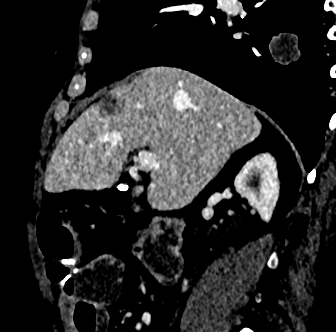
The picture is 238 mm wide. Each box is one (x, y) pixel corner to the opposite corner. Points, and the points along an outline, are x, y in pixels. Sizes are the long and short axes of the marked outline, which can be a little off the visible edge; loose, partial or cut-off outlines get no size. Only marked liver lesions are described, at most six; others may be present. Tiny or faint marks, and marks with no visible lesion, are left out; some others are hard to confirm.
Abdominal CT, portal venous phase, sagittal reconstruction, liver window, W 160 L 100.
There is a hypoattenuating lesion in the liver, measuring about 18 by 17 mm. Its attenuation is about 60 HU; the adjacent liver is about 105 HU. Position: (100, 93) to (122, 114).